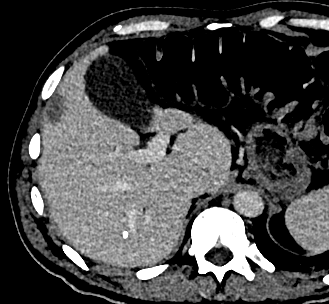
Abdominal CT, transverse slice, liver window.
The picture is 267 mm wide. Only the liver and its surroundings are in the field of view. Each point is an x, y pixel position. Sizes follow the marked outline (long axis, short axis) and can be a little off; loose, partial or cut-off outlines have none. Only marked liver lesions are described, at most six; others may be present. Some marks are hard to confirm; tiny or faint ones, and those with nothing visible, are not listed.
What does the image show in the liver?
Hypoattenuating lesion in the right lobe, about 23 x 15 mm.
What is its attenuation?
It measures about 50 HU against about 90 HU in the liver around it.